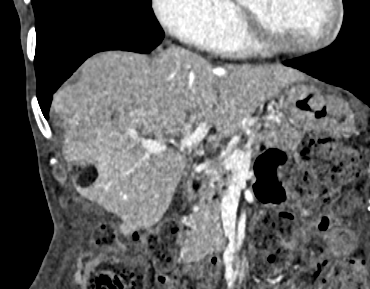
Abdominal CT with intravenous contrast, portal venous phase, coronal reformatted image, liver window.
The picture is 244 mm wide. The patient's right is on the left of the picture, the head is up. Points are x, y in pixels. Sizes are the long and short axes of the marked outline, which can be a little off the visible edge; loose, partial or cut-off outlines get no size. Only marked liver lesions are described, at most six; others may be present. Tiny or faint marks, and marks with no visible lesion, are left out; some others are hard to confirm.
Description: Two marked liver lesions are seen on this plane. (1) 19 by 16 mm round hypoattenuating lesion in the right hepatic lobe, at (83, 175). (2) 4 mm hypoattenuating lesion in the right liver lobe, at (114, 113). Lesion 2 is too small to characterize. Lesion 1 is hypoattenuating to the liver parenchyma by about 100 HU (30 versus 130 HU). It is well circumscribed.
Conclusion: Multiple liver lesions in the right lobe, up to 1.9 cm here.